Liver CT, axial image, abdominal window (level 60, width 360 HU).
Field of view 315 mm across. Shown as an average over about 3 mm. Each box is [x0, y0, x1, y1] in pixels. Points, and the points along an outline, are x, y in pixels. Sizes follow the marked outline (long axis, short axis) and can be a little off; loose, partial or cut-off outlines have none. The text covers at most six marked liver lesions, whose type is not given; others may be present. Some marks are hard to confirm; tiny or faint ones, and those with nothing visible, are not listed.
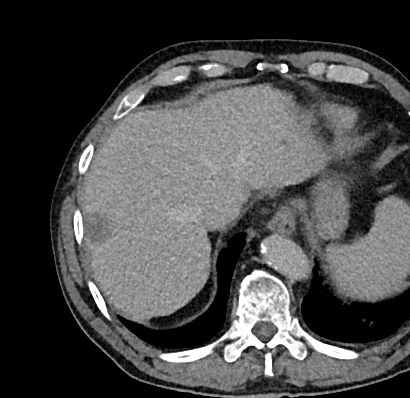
This slice shows at least two marked liver lesions. (1) 26 x 23 mm round hypoattenuating lesion in the right liver lobe, outline 93,212 105,214 112,223 111,236 101,243 92,243 85,235 85,217 87,214. (2) Hypoattenuating lesion, in the left liver lobe, at (293, 110). Lesion 1 measures about 45 HU against about 85 HU in the liver around it.